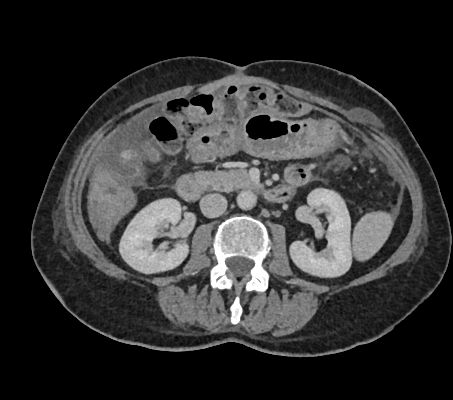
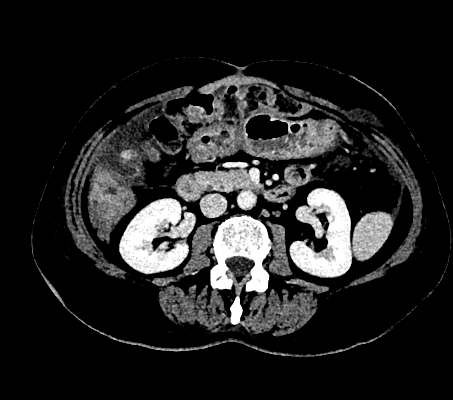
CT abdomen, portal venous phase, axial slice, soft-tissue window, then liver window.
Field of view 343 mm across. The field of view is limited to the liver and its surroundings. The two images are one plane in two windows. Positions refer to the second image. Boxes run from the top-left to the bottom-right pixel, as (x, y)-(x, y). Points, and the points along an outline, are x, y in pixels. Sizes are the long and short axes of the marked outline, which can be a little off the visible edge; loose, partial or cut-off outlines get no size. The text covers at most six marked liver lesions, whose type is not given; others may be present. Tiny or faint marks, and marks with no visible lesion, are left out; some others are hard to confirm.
One marked liver lesion appears as at least two separate parts on this slice. (1a) Slightly hypoattenuating part in the right lobe, at (99, 216). This slice passes near its lower end. (1b) Hypoattenuating part in the right lobe, at (111, 190). This slice passes near its lower end.